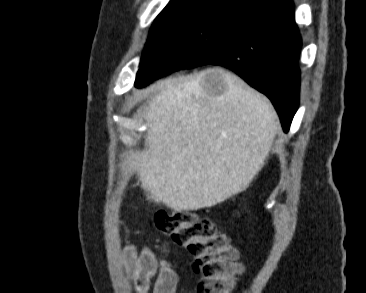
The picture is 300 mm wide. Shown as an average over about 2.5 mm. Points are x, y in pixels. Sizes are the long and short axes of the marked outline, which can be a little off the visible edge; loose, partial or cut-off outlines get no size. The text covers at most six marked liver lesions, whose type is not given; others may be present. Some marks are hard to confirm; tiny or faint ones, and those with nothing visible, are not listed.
Abdominal CT with intravenous contrast, portal venous phase, sagittal reformat, soft-tissue window, W 400 L 40.
- Findings: There is a round hypoattenuating, poorly enhancing lesion in the liver, abutting the liver capsule, measuring about 24 x 22 mm.
- Appearance: Its attenuation is about 55 HU; the adjacent liver is about 110 HU.
- Impression: Round hypoattenuating, poorly enhancing lesion in the liver, 2.4 cm on this plane.